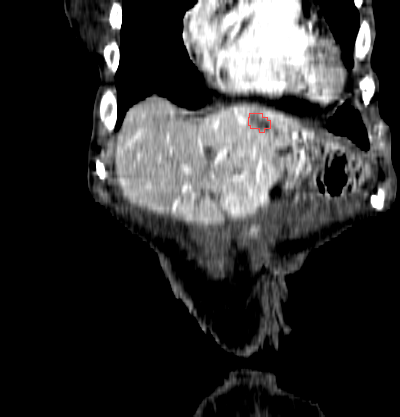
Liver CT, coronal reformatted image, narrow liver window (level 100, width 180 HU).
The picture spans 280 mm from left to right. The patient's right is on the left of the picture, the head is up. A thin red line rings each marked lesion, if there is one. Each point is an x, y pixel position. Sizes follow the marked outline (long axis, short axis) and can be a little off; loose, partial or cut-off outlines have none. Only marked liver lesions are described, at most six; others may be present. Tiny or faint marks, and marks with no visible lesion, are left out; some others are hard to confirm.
Description: This plane shows a hypoattenuating lesion in the left lobe, about 16 x 11 mm. It is hypoattenuating to the liver parenchyma by about 55 HU (85 versus 140 HU).
Conclusion: Hypoattenuating lesion in the left lobe, up to 1.6 cm here.